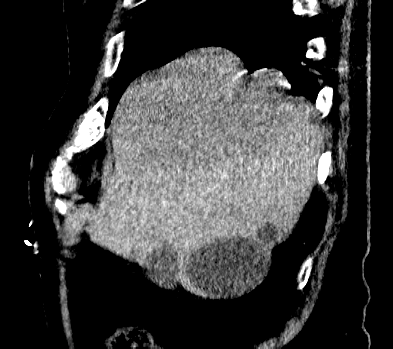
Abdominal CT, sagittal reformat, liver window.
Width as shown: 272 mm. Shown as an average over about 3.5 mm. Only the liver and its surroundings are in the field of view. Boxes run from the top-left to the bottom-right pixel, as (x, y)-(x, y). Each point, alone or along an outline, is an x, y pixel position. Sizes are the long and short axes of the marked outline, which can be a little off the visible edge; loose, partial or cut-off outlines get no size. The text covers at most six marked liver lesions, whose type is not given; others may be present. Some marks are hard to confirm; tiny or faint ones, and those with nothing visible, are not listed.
FINDINGS: One marked liver lesion appears as two separate parts on this plane. (1a) Hypoattenuating part, 5.7 x 4.2 cm, in the right hepatic lobe, within (187, 237)-(269, 297). (1b) Rounded hypoattenuating part, 1.5 x 1.5 cm, in the right liver lobe, toward the back, within (257, 223)-(277, 242). Part 1a is hypoattenuating to the liver parenchyma by about 40 HU (15 versus 55 HU).